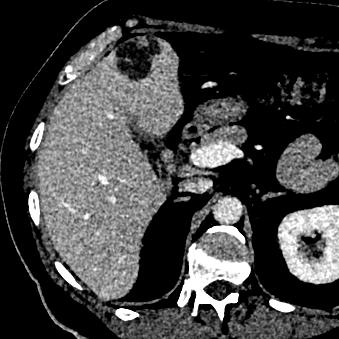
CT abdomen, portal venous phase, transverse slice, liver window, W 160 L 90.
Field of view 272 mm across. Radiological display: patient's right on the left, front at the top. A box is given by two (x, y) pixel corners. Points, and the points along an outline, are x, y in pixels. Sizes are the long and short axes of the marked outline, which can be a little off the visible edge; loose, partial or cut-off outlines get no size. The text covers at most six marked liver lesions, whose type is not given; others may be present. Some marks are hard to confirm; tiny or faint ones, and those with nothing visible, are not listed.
FINDINGS: There is a hypoattenuating focal lesion in the liver, measuring about 42 x 33 mm. It measures about 20 HU against about 100 HU in the liver around it. Outline: (148, 36) (155, 36) (159, 40) (159, 50) (150, 59) (150, 70) (141, 79) (134, 79) (122, 74) (115, 64) (115, 55) (118, 46) (124, 41) (135, 41) (141, 46) (144, 43) (145, 38).
IMPRESSION: Hypoattenuating focal lesion, 4.2 cm, in the liver.